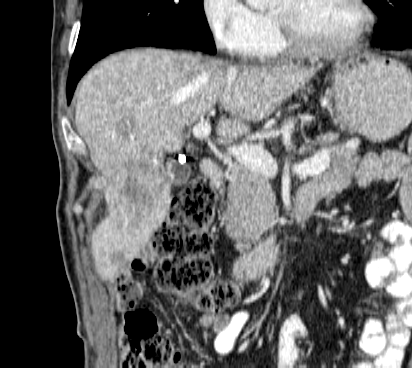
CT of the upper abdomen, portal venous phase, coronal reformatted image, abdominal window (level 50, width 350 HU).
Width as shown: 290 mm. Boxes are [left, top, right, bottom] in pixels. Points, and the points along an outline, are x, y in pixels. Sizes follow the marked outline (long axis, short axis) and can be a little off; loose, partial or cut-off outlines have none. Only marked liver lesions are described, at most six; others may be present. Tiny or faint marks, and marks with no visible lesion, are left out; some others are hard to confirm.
On this image: Three focal liver lesions are marked on this plane. (1) Hypoattenuating lesion, in the right liver lobe, at (144, 181). (2) 16 x 13 mm round hypoattenuating lesion in the right liver lobe, within [116, 116, 134, 137]. (3) Hypoattenuating lesion, 10 x 9 mm, in the right lobe, within [111, 251, 123, 263]. Lesion 1 is hypoattenuating to the liver parenchyma by about 30 HU (85 versus 115 HU). It enhances unevenly, from about 55 to 120 HU.
IMPRESSION: Three liver lesions in the right lobe on this plane. All are hypoattenuating to the liver.